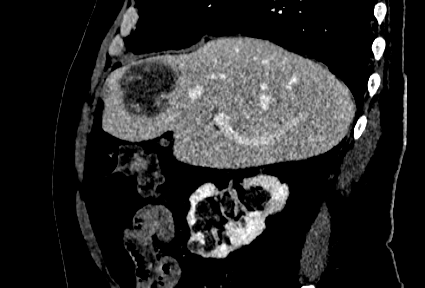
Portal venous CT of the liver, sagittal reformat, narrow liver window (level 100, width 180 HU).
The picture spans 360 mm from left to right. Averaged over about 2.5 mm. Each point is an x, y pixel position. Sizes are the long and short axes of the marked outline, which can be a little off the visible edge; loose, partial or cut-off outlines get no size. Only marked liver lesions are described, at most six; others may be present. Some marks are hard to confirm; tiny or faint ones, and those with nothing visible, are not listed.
{"findings": "A round hypoattenuating, poorly enhancing lesion is seen in the liver; it measures about 53 x 47 mm on this plane.", "appearance": "It is hypoattenuating to the liver parenchyma by about 70 HU (40 versus 110 HU).", "impression": "Round hypoattenuating, poorly enhancing lesion in the liver, up to 5.3 cm here."}